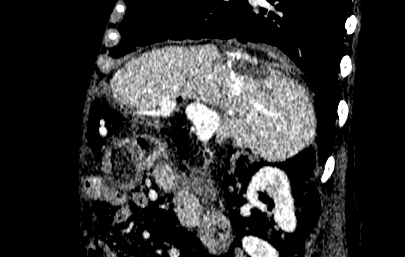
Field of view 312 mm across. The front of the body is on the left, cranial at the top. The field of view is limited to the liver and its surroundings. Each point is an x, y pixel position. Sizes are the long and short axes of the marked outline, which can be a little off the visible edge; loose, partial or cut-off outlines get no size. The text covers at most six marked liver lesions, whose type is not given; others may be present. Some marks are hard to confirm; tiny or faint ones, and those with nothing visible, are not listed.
CT of the liver, portal venous phase, sagittal reformat, liver window, W 150 L 80.
This plane shows a hypoattenuating mass in the right liver lobe. It measures about 55 HU against about 100 HU in the liver around it. It enhances only in part, measuring from about 35 to 95 HU. It lies at (256, 67).